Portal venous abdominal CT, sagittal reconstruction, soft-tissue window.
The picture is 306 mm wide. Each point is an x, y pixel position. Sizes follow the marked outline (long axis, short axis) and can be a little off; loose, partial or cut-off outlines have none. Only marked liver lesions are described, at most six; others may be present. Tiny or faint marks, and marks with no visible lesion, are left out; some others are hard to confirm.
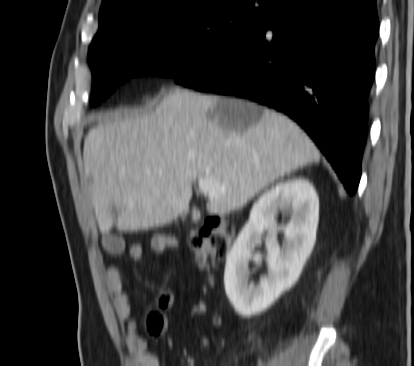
Two focal liver lesions are marked on this plane. (1) 42 x 27 mm hypoattenuating mass lesion in the right hepatic lobe, at (235, 117). (2) Hypoattenuating lesion, in the liver, at (89, 179). Lesion 1 is hypoattenuating to the liver parenchyma by about 70 HU (25 versus 95 HU).